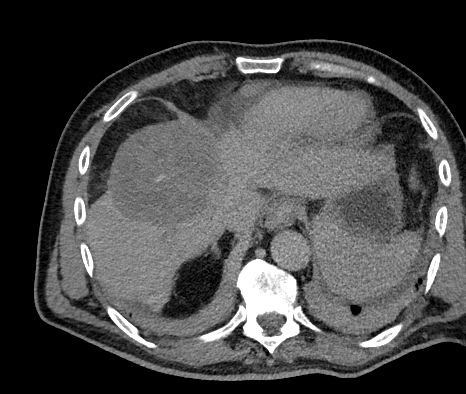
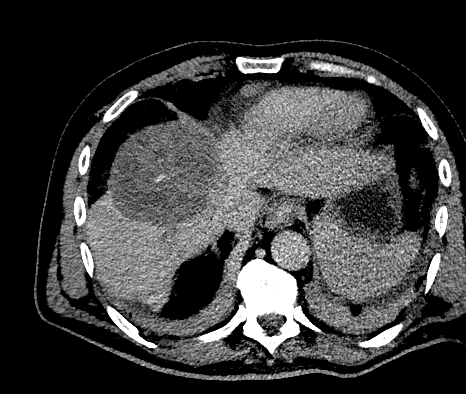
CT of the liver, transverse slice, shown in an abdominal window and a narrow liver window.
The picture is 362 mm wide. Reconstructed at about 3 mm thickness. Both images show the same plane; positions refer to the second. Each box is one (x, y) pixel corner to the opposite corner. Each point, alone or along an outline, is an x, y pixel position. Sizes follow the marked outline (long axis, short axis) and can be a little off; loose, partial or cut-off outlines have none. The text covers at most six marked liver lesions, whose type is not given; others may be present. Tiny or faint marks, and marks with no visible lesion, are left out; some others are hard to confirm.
There is a rounded hypoattenuating mass mostly in the right hepatic lobe, measuring about 93 x 78 mm. It measures about 40 HU against about 65 HU in the liver around it. Its edge follows 173,124 192,124 213,139 217,150 221,176 207,192 206,206 201,212 191,218 176,223 170,228 166,228 151,221 134,219 124,215 113,203 109,190 109,183 113,168 127,154 131,141 136,135 151,128.